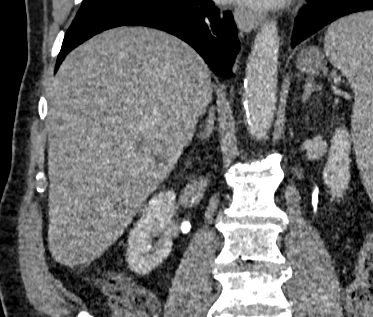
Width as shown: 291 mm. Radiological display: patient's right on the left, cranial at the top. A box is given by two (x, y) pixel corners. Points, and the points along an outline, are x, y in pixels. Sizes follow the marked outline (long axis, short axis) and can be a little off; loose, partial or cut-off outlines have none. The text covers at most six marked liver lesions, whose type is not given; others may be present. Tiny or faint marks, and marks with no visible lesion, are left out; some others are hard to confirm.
CT abdomen with intravenous contrast, portal venous phase, coronal reconstruction, soft-tissue window.
Description: Hypoattenuating lesion in the right lobe. It measures about 60 HU against about 80 HU in the liver around it. It enhances only in part, measuring from about 0 to 95 HU. Position: (157, 150).
IMPRESSION: Hypoattenuating lesion in the right lobe on this plane.